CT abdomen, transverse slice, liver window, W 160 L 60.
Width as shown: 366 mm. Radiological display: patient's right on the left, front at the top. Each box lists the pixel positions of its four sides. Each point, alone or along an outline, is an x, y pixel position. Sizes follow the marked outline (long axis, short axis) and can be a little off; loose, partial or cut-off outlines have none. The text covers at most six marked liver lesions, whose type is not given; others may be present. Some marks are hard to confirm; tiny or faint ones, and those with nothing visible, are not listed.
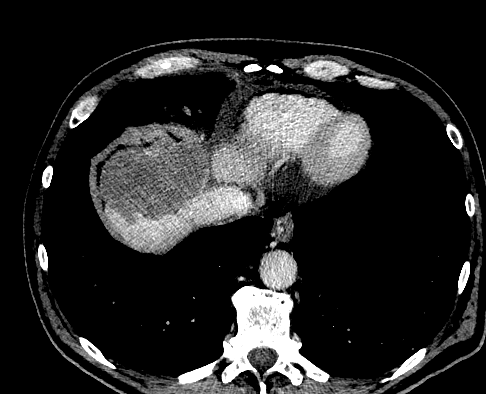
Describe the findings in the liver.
There is a large hypoattenuating mass lesion mainly in the right lobe.
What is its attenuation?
Its attenuation is about 45 HU; the adjacent liver is about 80 HU.
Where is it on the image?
Location on the image: (164, 182).